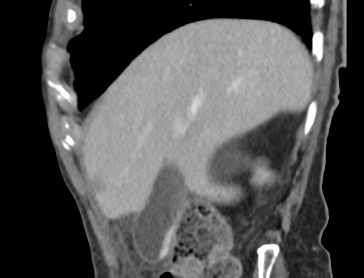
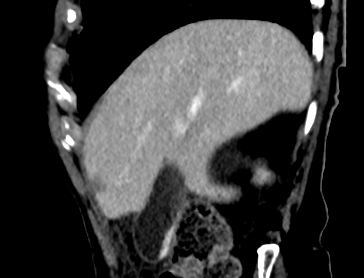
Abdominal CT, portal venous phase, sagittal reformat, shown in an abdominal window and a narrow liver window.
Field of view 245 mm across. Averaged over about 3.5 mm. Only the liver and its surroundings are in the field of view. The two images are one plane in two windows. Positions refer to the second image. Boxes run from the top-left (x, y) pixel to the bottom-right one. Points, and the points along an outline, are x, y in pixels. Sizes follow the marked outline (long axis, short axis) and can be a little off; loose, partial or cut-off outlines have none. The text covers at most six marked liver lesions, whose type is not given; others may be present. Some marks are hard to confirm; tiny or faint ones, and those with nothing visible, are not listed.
- Findings: This plane shows a rounded hypoattenuating lesion in the right lobe, toward the front, about 11 by 10 mm.
- Appearance: It is hypoattenuating to the liver parenchyma by about 35 HU (75 versus 110 HU).
- Position: (91, 177) to (105, 191).
- Impression: Rounded hypoattenuating lesion, 1.1 cm, in the right lobe.